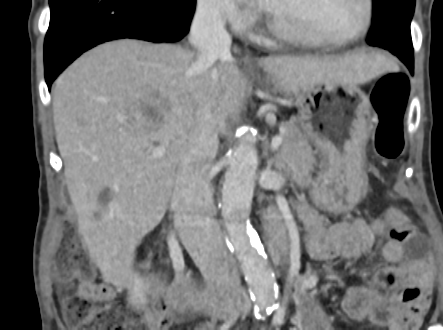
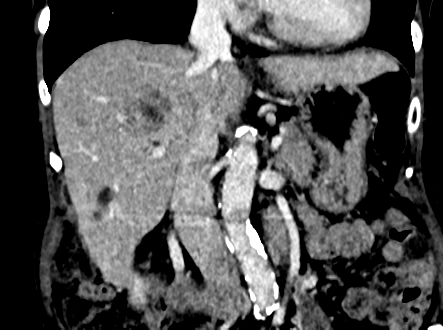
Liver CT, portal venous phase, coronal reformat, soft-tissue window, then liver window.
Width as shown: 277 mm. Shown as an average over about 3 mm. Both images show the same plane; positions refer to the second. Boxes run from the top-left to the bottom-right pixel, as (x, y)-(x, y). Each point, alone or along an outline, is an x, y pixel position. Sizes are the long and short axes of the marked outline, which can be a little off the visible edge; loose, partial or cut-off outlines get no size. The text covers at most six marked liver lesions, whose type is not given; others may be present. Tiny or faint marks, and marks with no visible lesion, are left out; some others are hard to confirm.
There are three marked areas on this plane; they are parts of two liver lesions. (1) Hypoattenuating lesion, mainly in the right lobe, at (152, 106). (2a) Hypoattenuating part, 13 x 10 mm, in the right liver lobe, outline (102, 187) (109, 187) (113, 194) (111, 201) (106, 205) (98, 204) (96, 199) (96, 195). (2b) Hypoattenuating part, 7 mm, in the right hepatic lobe, outline (93, 211) (101, 211) (102, 217) (99, 220) (95, 220) (92, 217). Lesion 1's attenuation is about 70 HU; the adjacent liver is about 100 HU.